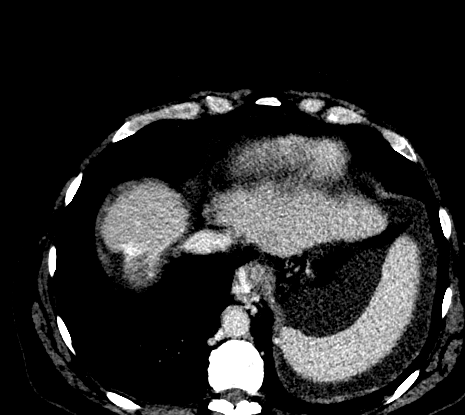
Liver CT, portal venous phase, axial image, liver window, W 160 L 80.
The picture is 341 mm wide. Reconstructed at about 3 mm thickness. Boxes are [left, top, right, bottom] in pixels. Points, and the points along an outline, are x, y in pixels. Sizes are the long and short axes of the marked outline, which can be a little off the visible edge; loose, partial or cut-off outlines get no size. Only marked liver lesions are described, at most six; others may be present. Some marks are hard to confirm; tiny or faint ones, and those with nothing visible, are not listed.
Description: This slice shows a hypoattenuating lesion mostly in the right hepatic lobe, subcapsular. This slice passes near its upper end. It measures about 65 HU against about 100 HU in the liver around it. Position: (138, 276).
Conclusion: Hypoattenuating lesion mostly in the right hepatic lobe.